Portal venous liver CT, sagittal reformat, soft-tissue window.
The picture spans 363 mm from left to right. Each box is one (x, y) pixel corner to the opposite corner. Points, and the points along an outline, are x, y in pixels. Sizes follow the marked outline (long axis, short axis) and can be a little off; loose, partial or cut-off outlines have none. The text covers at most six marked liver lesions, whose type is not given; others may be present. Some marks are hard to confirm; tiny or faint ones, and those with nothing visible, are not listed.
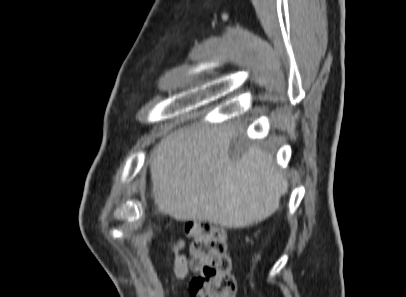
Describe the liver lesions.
A hypoattenuating, poorly enhancing focal lesion is seen in the right lobe; it measures about 2.0 x 1.5 cm on this plane.
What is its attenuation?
It is hypoattenuating to the liver parenchyma by about 50 HU (40 versus 90 HU).
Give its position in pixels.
Outline: 235,139 242,141 245,145 245,151 242,154 241,158 239,158 238,160 232,160 231,158 229,158 228,153 230,145 232,141 234,141.